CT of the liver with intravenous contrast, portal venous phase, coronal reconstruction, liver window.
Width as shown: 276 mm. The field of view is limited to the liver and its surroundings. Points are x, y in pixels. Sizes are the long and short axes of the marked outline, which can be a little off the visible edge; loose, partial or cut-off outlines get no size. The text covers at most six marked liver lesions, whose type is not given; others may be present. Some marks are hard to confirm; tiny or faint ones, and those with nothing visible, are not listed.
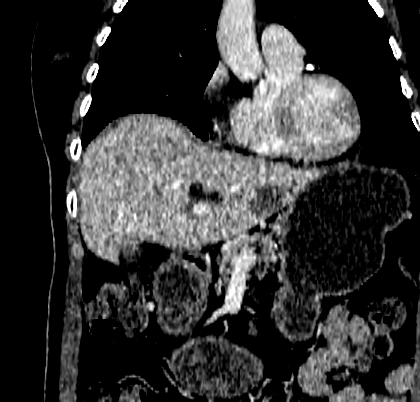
On this image: This plane shows a hypoattenuating focal lesion in the left liver lobe, about 25 x 21 mm. It measures about 50 HU against about 105 HU in the liver around it. It enhances only in part, measuring from about 25 to 85 HU. Its margin is well defined.
IMPRESSION: Hypoattenuating focal lesion in the left liver lobe, up to 2.5 cm here.